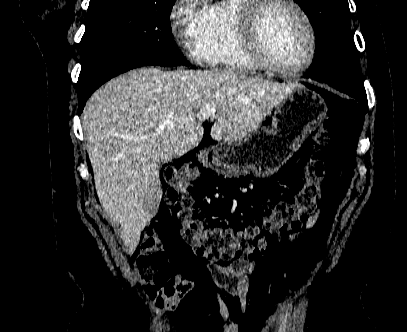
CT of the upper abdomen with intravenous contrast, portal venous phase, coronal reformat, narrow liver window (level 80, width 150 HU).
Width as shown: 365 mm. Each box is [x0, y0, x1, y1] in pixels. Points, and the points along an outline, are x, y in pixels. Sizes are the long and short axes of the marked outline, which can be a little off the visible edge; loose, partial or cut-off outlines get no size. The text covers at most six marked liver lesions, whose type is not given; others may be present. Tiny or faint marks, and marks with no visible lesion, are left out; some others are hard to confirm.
Mildly hypoattenuating lesion in the liver, abutting the liver capsule. Its attenuation is about 75 HU; the adjacent liver is about 90 HU. It lies at (152, 207).